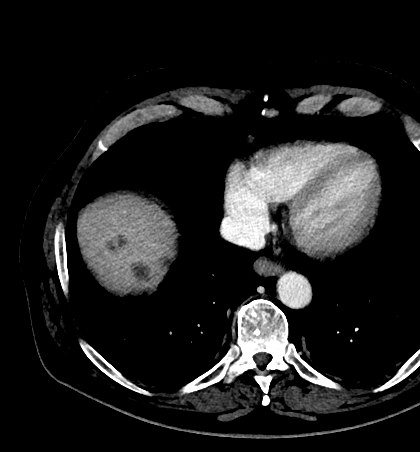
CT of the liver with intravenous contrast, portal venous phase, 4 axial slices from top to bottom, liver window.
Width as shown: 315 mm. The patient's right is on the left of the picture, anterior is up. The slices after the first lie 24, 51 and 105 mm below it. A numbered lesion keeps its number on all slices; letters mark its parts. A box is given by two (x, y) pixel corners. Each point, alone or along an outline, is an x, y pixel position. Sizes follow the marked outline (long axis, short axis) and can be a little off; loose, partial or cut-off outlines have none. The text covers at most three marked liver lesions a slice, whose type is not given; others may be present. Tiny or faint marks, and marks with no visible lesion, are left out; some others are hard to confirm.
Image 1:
This slice shows two marked liver lesions. (1) Poorly enhancing, hypoattenuating focal lesion, 1.7 x 1.2 cm, in the right lobe, within (131, 262)-(149, 280). (2) Oval hypoattenuating lesion, 1.6 x 0.9 cm, in the right lobe, within (106, 235)-(126, 250). Lesion 1 measures about 55 HU against about 100 HU in the liver around it.
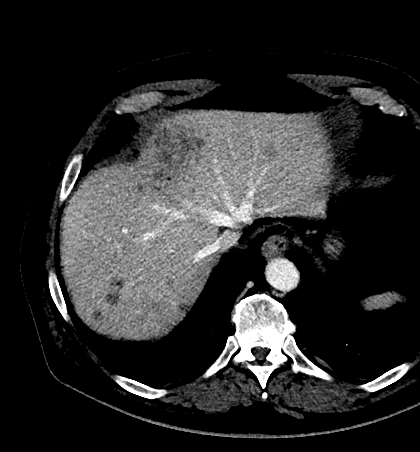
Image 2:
At least four marked liver lesions are seen on this slice. (3) 5.2 x 4.0 cm hypoattenuating lesion in the liver, within (147, 122)-(204, 187). (4) 2.0 x 1.0 cm hypoattenuating lesion in the right lobe, toward the back, within (106, 279)-(122, 303). (5) 0.8 cm hypoattenuating lesion in the right hepatic lobe, toward the back, within (92, 310)-(101, 319). At this size, lesion 5 is too small to characterize. Lesion 3 measures about 80 HU against about 105 HU in the liver around it.
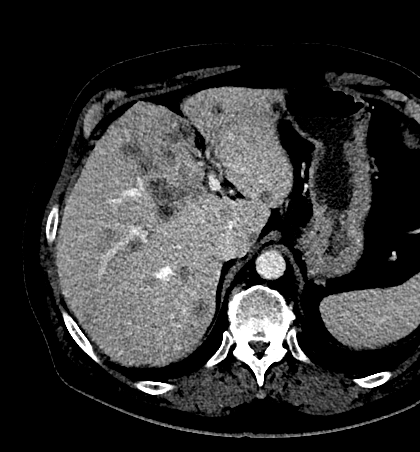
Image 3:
At least eight marked liver lesions are seen on this slice. (3) Large hypoattenuating mass lesion in the liver, at (171, 187). (6) Hypoattenuating lesion, 1.1 x 1.0 cm, in the right hepatic lobe, posteriorly, within (194, 301)-(207, 315). (7) 1.1 x 0.9 cm hypoattenuating lesion in the right hepatic lobe, within (128, 239)-(141, 250). Lesion 3's attenuation is about 85 HU; the adjacent liver is about 110 HU. It shows heterogeneous contrast enhancement, from about 50 to 110 HU.
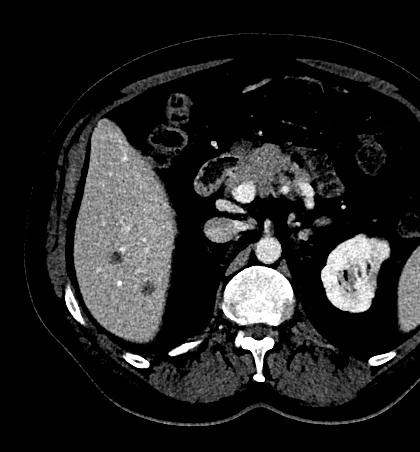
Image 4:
This slice shows two marked liver lesions. (8) Poorly enhancing, hypoattenuating lesion, 1.1 x 1.0 cm, in the right liver lobe, within (141, 282)-(155, 294). (9) Poorly enhancing, hypoattenuating lesion, 1.1 x 0.9 cm, in the right hepatic lobe, within (109, 252)-(122, 263). Lesion 8's attenuation is about 60 HU; the adjacent liver is about 115 HU. It is well circumscribed.
Summary: More than 15 liver lesions are marked in the scan in both lobes.